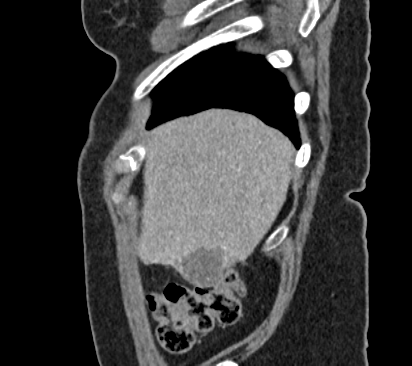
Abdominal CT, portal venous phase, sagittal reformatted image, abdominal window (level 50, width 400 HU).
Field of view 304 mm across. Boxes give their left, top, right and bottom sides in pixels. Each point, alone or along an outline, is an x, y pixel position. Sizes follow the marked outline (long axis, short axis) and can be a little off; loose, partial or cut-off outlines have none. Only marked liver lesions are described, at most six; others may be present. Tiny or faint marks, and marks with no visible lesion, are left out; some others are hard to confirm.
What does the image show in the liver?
Round poorly enhancing, hypoattenuating lesion in the right lobe, subcapsular, about 32 x 28 mm.
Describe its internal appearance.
It measures about 40 HU against about 90 HU in the liver around it.
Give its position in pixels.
Its bounding box is left=182, top=248, right=222, bottom=285.